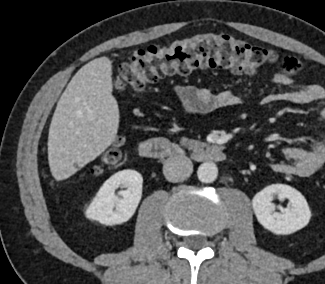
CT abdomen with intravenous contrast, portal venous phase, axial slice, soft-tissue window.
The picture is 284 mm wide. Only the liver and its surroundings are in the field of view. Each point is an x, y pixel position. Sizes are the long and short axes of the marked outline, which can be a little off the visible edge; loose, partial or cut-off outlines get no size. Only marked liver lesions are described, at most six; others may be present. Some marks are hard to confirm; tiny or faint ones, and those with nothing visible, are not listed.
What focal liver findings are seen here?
There is a hypoattenuating focal lesion in the right hepatic lobe, subcapsular, measuring about 6 mm. It is too small to characterize.
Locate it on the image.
It lies at (75, 165).